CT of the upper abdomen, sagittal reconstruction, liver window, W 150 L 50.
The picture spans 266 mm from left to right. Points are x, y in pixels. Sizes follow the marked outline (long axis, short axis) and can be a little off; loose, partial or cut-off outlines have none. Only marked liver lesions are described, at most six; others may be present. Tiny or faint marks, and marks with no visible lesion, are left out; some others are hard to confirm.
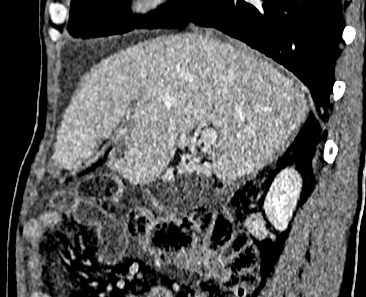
There is an ovoid hypoattenuating lesion in the liver, measuring about 15 x 11 mm. It measures about 40 HU against about 65 HU in the liver around it. It lies at (120, 145).